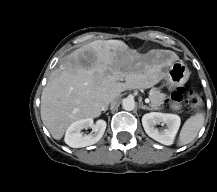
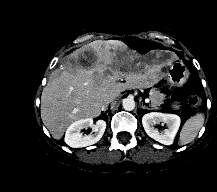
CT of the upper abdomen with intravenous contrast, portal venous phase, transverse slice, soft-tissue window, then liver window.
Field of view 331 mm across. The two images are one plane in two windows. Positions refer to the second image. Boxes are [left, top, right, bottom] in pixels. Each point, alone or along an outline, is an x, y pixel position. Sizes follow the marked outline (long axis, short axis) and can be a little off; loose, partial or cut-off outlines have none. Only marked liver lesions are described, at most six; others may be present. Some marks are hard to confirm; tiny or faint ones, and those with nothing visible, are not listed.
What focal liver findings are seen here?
This slice shows four marked areas, which belong to two liver lesions. (1a) Lobulated hypoattenuating part, 9.0 x 4.1 cm overall, in the left hepatic lobe, outline 120,47 134,51 139,54 152,54 157,51 164,51 167,54 167,59 164,62 153,64 144,73 135,73 134,72 122,73 118,70 112,70 109,65 112,60 112,53 110,50 111,49 115,50. (1b) 5.7 x 3.1 cm hypoattenuating part in the liver, outline 89,48 92,48 96,52 96,55 97,56 96,61 94,65 91,68 86,69 85,68 79,67 75,69 70,69 65,65 62,64 61,58 63,56 66,55 75,56 78,53. (1c) Hypoattenuating part, 0.9 cm, in the liver, outline 106,70 109,70 110,71 110,73 106,74 105,73 105,71. (2) Hypoattenuating lesion, in the left liver lobe, at (164, 72). This slice passes near its lower end.
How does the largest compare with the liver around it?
Part 1a's attenuation is about 70 HU; the adjacent liver is about 105 HU. It could be a cluster of lesions or two adjacent lesions that have merged.